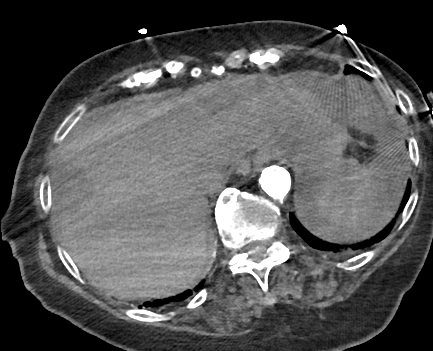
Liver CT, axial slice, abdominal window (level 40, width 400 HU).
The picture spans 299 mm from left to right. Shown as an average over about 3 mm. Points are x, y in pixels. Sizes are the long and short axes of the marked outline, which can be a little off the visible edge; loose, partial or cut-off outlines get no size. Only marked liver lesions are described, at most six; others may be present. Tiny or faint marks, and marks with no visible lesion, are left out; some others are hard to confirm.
- Findings: A hypoattenuating lesion is seen in the right hepatic lobe.
- Appearance: Its attenuation is about 30 HU; the adjacent liver is about 50 HU.
- Position: (67, 184).
- Impression: Hypoattenuating lesion in the right hepatic lobe.